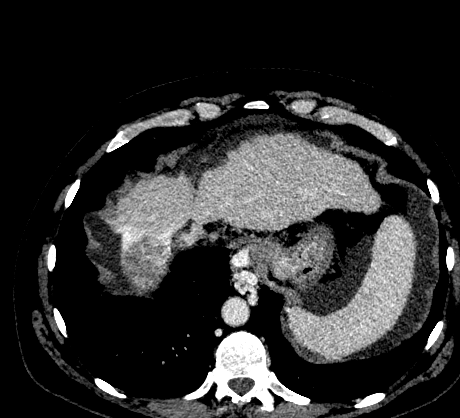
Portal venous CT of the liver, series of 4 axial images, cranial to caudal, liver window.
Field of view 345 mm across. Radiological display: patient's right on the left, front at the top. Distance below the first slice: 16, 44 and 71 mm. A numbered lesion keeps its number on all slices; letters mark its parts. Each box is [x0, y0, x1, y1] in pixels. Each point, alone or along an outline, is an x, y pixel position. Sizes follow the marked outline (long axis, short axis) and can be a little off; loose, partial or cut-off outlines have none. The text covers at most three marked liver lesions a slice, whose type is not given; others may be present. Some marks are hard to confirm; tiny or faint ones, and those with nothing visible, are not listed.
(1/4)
(1) There is a hypoattenuating lesion mainly in the right lobe, measuring about 35 by 28 mm. It measures about 80 HU against about 110 HU in the liver around it. Location on the image: [127, 237, 164, 282].
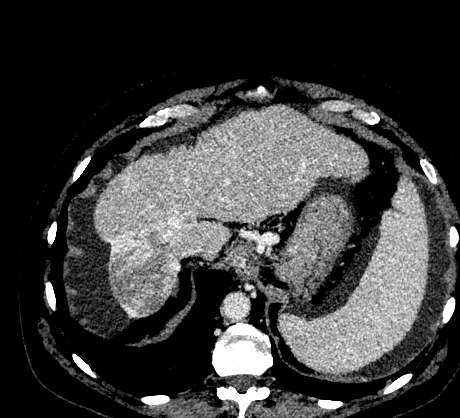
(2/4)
(1) This slice shows a hypoattenuating mass lesion mostly in the right hepatic lobe, subcapsular, about 65 by 46 mm. It is hypoattenuating to the liver parenchyma by about 30 HU (90 versus 120 HU). It enhances unevenly, from about 60 to 130 HU. Position: [109, 233, 171, 317].
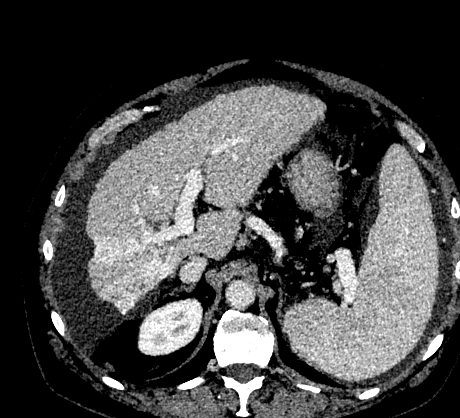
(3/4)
(1) A hypoattenuating lesion is seen in the right liver lobe, toward the back. It is larger on the slices above. It lies at (140, 288).
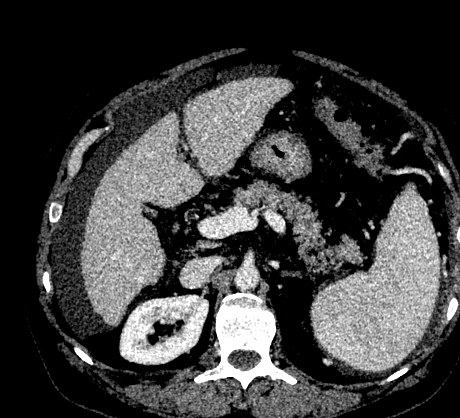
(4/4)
No focal liver lesion is marked on this slice. The liver measures about 105 HU.
Conclusion: The scan holds one marked liver lesion in the right lobe.